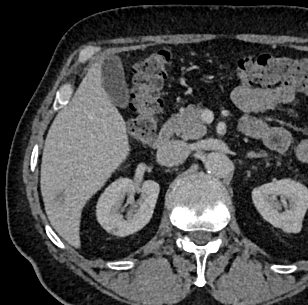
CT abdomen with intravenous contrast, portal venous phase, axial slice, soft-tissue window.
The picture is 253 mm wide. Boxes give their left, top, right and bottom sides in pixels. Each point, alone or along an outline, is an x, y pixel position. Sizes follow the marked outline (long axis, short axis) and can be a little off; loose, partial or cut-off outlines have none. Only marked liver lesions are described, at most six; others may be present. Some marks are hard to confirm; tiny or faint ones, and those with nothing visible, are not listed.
{"findings": "There is a hypoattenuating, poorly enhancing focal lesion in the right hepatic lobe.", "appearance": "Its attenuation is about 55 HU; the adjacent liver is about 90 HU.", "position": "It lies at (59, 199).", "impression": "Hypoattenuating, poorly enhancing focal lesion in the right hepatic lobe."}